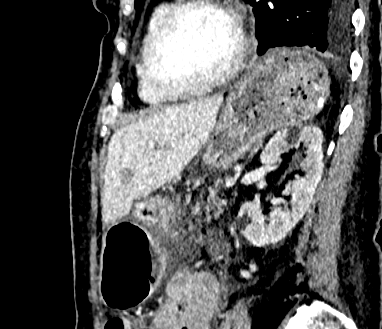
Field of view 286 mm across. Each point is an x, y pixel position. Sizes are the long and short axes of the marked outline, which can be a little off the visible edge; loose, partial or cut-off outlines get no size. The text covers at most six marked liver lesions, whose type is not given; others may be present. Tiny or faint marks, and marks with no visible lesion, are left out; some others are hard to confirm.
Abdominal CT, sagittal reformatted image, narrow liver window (level 40, width 150 HU).
- Findings: A hypoattenuating lesion is seen in the left liver lobe; it measures about 12 by 10 mm on this plane.
- Appearance: It measures about 55 HU against about 85 HU in the liver around it.
- Position: (126, 174).
- Impression: Hypoattenuating lesion in the left liver lobe, 1.2 cm on this plane.